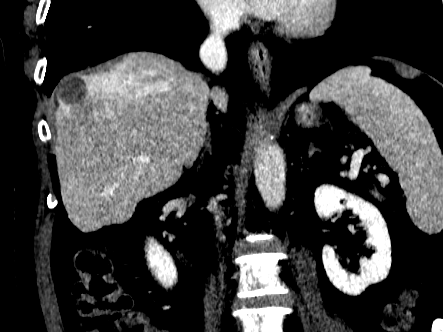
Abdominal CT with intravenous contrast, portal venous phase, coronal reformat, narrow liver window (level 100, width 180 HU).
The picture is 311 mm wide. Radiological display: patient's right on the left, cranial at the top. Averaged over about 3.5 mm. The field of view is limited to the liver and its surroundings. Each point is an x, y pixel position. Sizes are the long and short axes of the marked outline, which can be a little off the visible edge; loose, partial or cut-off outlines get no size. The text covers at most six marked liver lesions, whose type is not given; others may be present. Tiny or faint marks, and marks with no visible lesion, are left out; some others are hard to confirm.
- Findings: There is a hypoattenuating, poorly enhancing lesion in the right hepatic lobe, subcapsular, measuring about 2.3 x 2.2 cm.
- Appearance: It is hypoattenuating to the liver parenchyma by about 50 HU (60 versus 110 HU).
- Impression: Hypoattenuating, poorly enhancing lesion, 2.3 cm, in the right hepatic lobe.